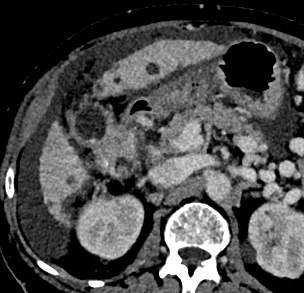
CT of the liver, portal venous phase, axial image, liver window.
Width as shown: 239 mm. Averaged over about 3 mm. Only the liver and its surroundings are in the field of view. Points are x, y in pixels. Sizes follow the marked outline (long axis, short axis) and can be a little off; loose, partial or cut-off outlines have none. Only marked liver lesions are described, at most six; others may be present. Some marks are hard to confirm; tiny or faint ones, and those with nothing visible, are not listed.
Findings: Four focal liver lesions are marked on this slice. (1) 11 by 10 mm hypoattenuating lesion in the left hepatic lobe, at (152, 68). (2) Hypoattenuating focal lesion in the right hepatic lobe, at (70, 180). It is larger on the slices below. (3) 5 mm hypoattenuating focal lesion in the right lobe, posteriorly, at (49, 203). (4) 4 mm hypoattenuating focal lesion in the liver, at (117, 80). Lesions 3 and 4 are too small to characterize. Lesion 1 measures about 20 HU against about 90 HU in the liver around it. It is well defined.
Summary: Four liver lesions in both lobes, the largest 1.1 cm on this slice. All are hypoattenuating to the liver.